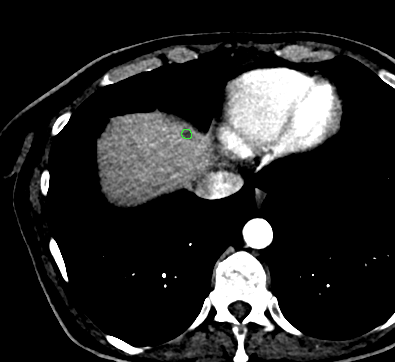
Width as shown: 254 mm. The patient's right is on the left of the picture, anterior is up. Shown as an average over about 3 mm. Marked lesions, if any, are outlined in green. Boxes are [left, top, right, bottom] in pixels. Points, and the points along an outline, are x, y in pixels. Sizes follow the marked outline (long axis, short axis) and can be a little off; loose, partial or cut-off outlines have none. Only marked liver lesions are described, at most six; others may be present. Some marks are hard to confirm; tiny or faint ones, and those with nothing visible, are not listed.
CT of the liver, axial slice, narrow liver window (level 110, width 200 HU).
This slice shows a hypoattenuating lesion in the liver, about 6 mm. It is too small to characterize.